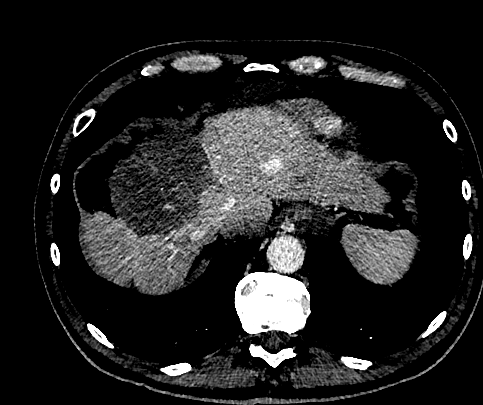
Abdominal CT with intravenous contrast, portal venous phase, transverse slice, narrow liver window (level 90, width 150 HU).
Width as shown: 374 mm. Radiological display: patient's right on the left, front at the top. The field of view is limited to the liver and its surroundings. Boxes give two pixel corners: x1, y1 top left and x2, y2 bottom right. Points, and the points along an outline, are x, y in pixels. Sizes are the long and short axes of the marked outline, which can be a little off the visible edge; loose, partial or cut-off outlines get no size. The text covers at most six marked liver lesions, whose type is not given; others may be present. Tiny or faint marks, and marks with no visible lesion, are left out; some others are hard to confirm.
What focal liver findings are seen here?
Two marked liver lesions are seen on this slice. (1) 91 by 71 mm hypoattenuating, poorly enhancing lesion mainly in the right lobe, abutting the liver capsule, outline 178,127 188,129 195,136 198,145 199,160 208,175 208,181 198,196 193,217 178,228 173,228 167,233 138,235 124,222 115,209 109,183 110,178 112,174 134,154 137,148 144,141 162,137 169,131. (2) Hypoattenuating focal lesion, in the left liver lobe, at (299, 177). It is larger on the slices below.
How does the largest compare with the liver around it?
Lesion 1 measures about 40 HU against about 90 HU in the liver around it.